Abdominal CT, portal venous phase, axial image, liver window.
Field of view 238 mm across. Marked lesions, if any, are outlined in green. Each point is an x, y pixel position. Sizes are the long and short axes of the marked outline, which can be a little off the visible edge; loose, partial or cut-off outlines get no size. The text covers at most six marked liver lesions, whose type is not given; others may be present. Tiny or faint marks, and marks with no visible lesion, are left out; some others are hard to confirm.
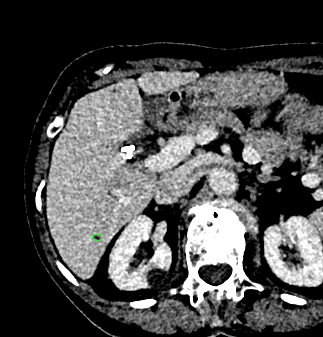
- Findings: Hypoattenuating lesion in the right lobe, toward the back, about 0.6 x 0.4 cm. It is too small to characterize.
- Impression: Hypoattenuating lesion, 6 mm, in the right lobe.